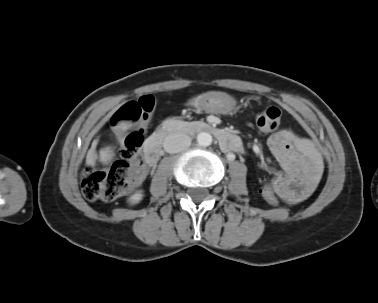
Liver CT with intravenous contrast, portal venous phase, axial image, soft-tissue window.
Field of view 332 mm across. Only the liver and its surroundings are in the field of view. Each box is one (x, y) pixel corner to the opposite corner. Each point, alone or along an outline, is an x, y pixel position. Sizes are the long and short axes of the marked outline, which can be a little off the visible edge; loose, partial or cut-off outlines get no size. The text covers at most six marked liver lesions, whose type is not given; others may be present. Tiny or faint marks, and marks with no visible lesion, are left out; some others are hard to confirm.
{"findings": "There is a hypoattenuating lesion in the right liver lobe. This slice passes near its lower end.", "appearance": "It measures about 80 HU against about 115 HU in the liver around it.", "position": "(108, 154).", "impression": "Hypoattenuating lesion in the right liver lobe."}